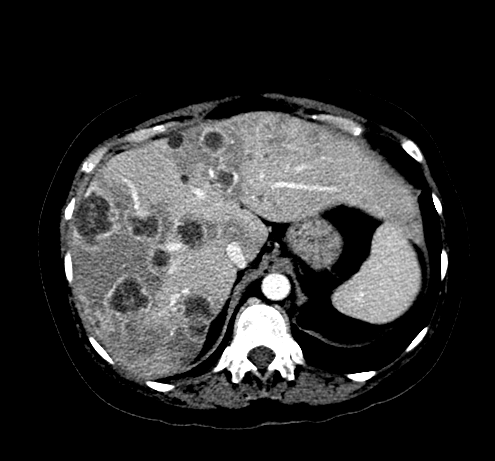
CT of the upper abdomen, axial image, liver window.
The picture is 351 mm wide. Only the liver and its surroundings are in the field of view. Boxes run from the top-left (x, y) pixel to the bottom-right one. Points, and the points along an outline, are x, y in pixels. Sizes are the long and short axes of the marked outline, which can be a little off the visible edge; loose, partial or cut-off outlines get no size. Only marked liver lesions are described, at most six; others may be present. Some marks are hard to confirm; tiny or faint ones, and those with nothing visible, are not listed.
Findings: There are at least eight marked areas on this slice; they are parts of at least five liver lesions. (1a) Large hypoattenuating part in the right hepatic lobe, at (129, 296). (1b) 37 x 32 mm round hypoattenuating part in the right liver lobe, within (73, 193) to (117, 244). (2) Hypoattenuating mass lesion, mainly in the right lobe, subcapsular, at (198, 313). (1c) Hypoattenuating part in the right liver lobe, at (195, 234). (3a) Hypoattenuating part, in the left lobe, at (213, 141). This slice passes near its upper end. (3b) Round hypoattenuating part, in the liver, at (175, 139). It is larger on the slices below.
Conclusion: Multiple liver lesions in both lobes. All are hypoattenuating to the liver.